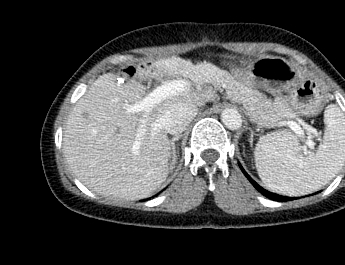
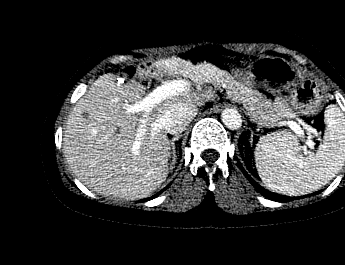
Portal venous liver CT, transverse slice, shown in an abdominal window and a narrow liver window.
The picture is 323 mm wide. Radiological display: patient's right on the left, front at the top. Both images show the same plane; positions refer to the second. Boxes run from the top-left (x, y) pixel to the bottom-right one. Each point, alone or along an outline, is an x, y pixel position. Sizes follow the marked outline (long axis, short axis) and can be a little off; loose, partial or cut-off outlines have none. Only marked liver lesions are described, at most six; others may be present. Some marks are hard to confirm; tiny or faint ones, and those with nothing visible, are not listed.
- Findings: Hypoattenuating lesion in the right liver lobe, about 7 mm. At this size it is too small to characterize.
- Position: Its edge follows 83,112 86,112 88,114 88,116 86,118 82,116.
- Impression: Hypoattenuating lesion in the right liver lobe, 7 mm on this slice.